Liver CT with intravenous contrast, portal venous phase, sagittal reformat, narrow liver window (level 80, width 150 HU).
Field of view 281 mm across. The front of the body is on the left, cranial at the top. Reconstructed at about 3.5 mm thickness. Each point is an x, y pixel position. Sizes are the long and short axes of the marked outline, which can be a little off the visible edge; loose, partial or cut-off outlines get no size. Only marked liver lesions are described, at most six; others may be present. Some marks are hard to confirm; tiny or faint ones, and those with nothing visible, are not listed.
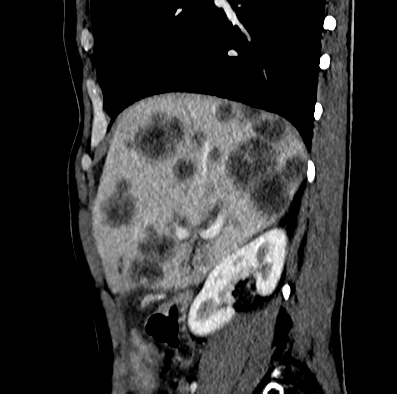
Description: There are seven marked areas on this plane; they are parts of four liver lesions. (1) Lobulated hypoattenuating, poorly enhancing lesion in the right lobe, subcapsular, 91 x 48 mm overall, at (257, 167). (2a) 44 x 35 mm hypoattenuating, poorly enhancing part in the liver, at (158, 139). (3a) Poorly enhancing, hypoattenuating part, 44 x 27 mm, in the liver, at (157, 247). (3b) 36 x 24 mm ovoid poorly enhancing, hypoattenuating part in the liver, at (118, 209). (2b) 19 x 17 mm rounded poorly enhancing, hypoattenuating part in the liver, at (184, 168). (2c) 12 x 9 mm hypoattenuating, poorly enhancing part in the right hepatic lobe, at (197, 138). Lesion 1 measures about 45 HU against about 90 HU in the liver around it. Its outline is notched, as when neighboring lesions touch.
Summary: Multiple liver lesions, up to 9.1 cm here. All are hypoattenuating to the liver.